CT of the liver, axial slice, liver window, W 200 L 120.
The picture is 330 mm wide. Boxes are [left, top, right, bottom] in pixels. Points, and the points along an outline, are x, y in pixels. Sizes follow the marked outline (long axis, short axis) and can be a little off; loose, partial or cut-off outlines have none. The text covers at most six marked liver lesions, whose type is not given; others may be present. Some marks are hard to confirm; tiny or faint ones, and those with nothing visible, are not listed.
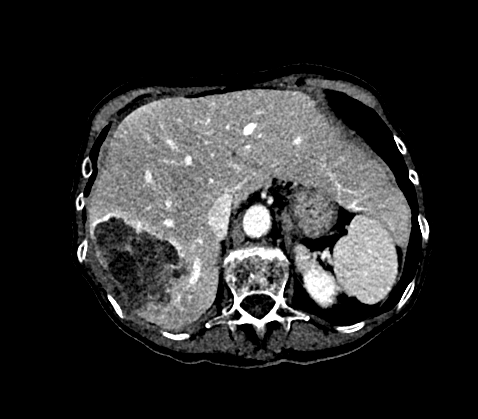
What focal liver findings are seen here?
There is an ovoid hypoattenuating mass lesion in the right liver lobe, measuring about 7.3 x 5.3 cm.
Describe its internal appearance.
It measures about 60 HU against about 140 HU in the liver around it. It is heterogeneous, ranging from about 30 to 100 HU. It is well defined.
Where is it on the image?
Its edge follows 112,218 122,220 140,230 166,240 176,249 179,261 187,269 187,272 177,278 172,284 170,289 171,297 166,304 152,304 140,307 123,302 117,297 114,285 103,268 95,243 95,228 97,225.